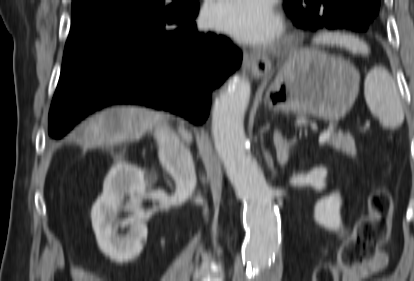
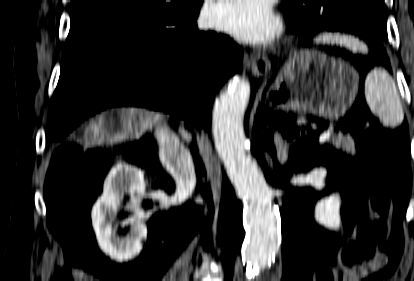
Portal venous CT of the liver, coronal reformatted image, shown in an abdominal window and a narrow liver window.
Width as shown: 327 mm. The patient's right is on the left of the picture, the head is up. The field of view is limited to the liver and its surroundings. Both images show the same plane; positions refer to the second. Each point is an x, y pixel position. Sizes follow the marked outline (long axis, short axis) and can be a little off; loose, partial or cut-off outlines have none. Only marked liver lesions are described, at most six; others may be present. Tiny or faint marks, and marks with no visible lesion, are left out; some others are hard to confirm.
- Findings: Lobulated mass in the liver, subcapsular.
- Appearance: It is partially enhancing, ranging from about 25 to 75 HU. Its outline is notched, as when neighboring lesions touch.
- Position: (113, 123).
- Impression: Lobulated mass in the liver on this plane.